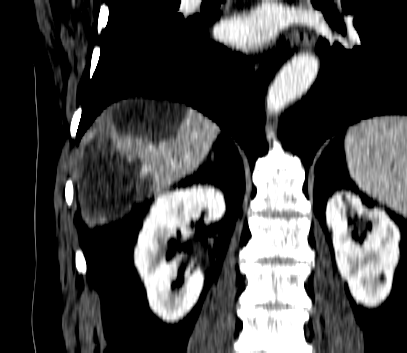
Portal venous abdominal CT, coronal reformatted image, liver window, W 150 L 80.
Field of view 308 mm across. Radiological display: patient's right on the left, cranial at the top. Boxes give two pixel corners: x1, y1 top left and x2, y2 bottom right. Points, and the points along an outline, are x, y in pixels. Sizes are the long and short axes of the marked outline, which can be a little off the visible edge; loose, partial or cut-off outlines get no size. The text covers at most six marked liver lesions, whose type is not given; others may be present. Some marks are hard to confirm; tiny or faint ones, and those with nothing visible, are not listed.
On this image: One marked liver lesion appears as two separate parts on this plane. (1a) 68 by 61 mm hypoattenuating part in the right liver lobe, subcapsular, within x1=74 y1=132 x2=153 y2=220. (1b) 61 by 36 mm hypoattenuating part in the right lobe, subcapsular, within x1=110 y1=99 x2=187 y2=144. Part 1a is hypoattenuating to the liver parenchyma by about 50 HU (30 versus 80 HU).